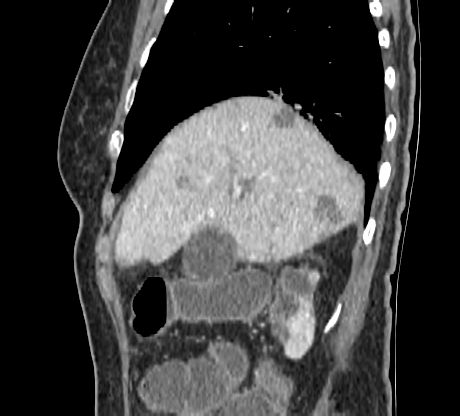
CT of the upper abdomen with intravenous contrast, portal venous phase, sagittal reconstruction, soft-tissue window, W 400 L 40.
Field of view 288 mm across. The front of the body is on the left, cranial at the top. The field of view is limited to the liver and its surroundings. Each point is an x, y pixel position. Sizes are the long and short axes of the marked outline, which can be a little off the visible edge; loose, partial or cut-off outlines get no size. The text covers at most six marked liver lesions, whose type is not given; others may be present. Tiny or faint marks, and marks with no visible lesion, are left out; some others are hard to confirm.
Three marked liver lesions are seen on this plane. (1) Poorly enhancing, hypoattenuating focal lesion, 2.1 x 1.6 cm, in the right liver lobe, toward the back, at (327, 210). (2) 1.4 x 1.4 cm rounded hypoattenuating focal lesion in the right liver lobe, subcapsular, at (284, 119). (3) Hypoattenuating lesion, 0.9 x 0.7 cm, in the liver, at (181, 183). At this size, lesion 3 is too small to characterize. Lesion 1 is hypoattenuating to the liver parenchyma by about 70 HU (55 versus 125 HU). It is well circumscribed.